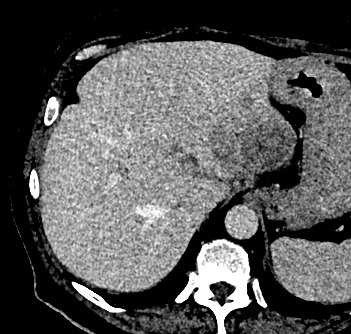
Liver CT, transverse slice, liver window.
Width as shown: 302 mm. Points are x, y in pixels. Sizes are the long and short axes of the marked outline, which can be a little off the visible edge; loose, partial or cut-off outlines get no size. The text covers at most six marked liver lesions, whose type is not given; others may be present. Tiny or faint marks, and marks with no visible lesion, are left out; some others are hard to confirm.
- Findings: This slice shows three marked areas, which belong to two liver lesions. (1) Hypoattenuating mass, 7.7 x 6.5 cm, in the left lobe, subcapsular, at (248, 142). (2a) Hypoattenuating part in the liver, at (188, 161). (2b) Hypoattenuating part, in the liver, at (175, 149).
- Appearance: Lesion 1's attenuation is about 75 HU; the adjacent liver is about 100 HU.
- Impression: Multiple liver lesions, up to 7.7 cm here. All are hypoattenuating to the liver.